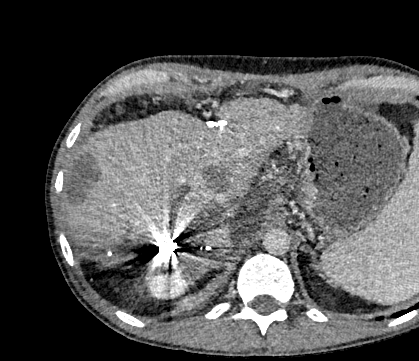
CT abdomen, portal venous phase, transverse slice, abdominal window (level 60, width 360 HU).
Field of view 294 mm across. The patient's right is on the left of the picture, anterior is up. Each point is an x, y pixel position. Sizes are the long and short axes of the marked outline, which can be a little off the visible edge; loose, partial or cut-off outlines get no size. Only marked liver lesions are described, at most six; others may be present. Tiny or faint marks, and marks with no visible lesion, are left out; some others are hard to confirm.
This slice shows at least two marked liver lesions. (1) 3.8 x 2.4 cm oval poorly enhancing, hypoattenuating mass lesion in the right hepatic lobe, at (84, 172). (2) Round hypoattenuating, poorly enhancing lesion in the liver, at (217, 178). This slice passes near its lower end. Lesion 1's attenuation is about 35 HU; the adjacent liver is about 95 HU.